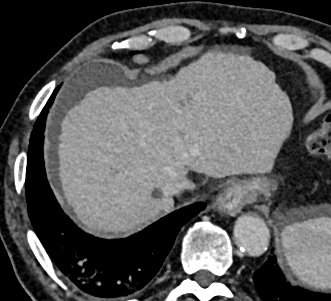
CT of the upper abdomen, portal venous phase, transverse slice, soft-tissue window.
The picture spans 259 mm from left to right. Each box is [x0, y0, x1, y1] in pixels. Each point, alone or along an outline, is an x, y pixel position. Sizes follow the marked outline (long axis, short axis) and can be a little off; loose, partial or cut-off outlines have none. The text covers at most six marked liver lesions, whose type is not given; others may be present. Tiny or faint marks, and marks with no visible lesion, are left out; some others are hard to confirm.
A hypoattenuating lesion is seen in the liver; it measures about 1.0 x 0.9 cm on this slice. It is hypoattenuating to the liver parenchyma by about 90 HU (10 versus 100 HU). It is well circumscribed. It lies within [151, 188, 162, 198].